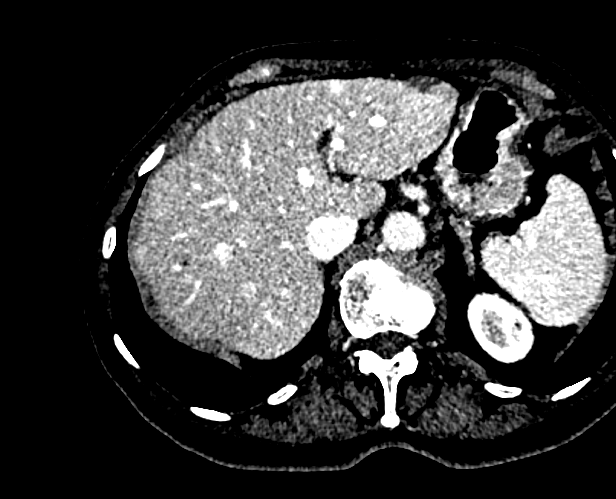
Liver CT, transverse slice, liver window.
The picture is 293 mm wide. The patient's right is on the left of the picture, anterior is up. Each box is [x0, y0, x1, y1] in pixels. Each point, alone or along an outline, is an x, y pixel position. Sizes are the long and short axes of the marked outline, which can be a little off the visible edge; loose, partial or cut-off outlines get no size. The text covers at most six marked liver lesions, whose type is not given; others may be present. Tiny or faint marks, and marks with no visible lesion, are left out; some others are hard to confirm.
Hypoattenuating lesion in the left liver lobe, abutting the liver capsule. It is larger on the slices below. Position: (419, 83).